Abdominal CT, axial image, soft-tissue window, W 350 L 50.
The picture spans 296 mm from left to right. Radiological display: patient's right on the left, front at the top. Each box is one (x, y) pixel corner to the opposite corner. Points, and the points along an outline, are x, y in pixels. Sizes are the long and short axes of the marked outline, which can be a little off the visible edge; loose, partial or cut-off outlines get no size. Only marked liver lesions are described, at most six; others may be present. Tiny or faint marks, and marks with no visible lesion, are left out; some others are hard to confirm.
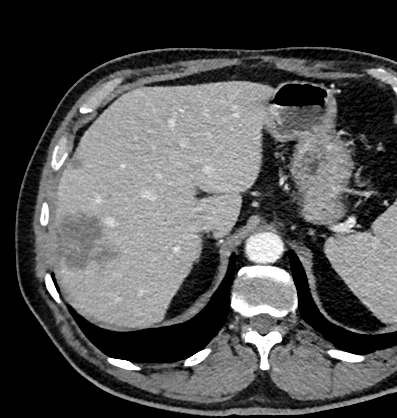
- Findings: Two marked liver lesions are seen on this slice. (1) Hypoattenuating mass, 50 by 43 mm, in the right liver lobe, within (54, 213) to (116, 269). (2) Hypoattenuating focal lesion, 9 mm, in the right liver lobe, within (71, 158) to (82, 167). Lesion 2 is too small to characterize.
- Appearance: Lesion 1 measures about 50 HU against about 100 HU in the liver around it.
- Impression: Two liver lesions in the right lobe, the largest 5.0 cm on this slice.